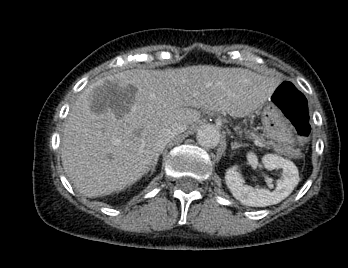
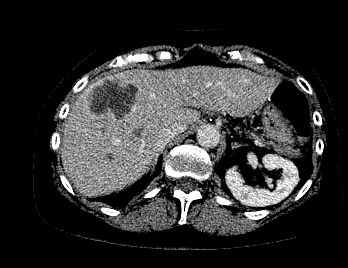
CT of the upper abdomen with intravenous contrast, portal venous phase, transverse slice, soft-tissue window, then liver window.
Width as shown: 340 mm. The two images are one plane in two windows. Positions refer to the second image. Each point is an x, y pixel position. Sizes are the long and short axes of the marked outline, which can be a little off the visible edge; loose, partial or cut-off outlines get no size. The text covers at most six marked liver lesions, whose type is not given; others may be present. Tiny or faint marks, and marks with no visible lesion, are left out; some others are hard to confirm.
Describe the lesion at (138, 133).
Hypoattenuating, poorly enhancing lesion in the right lobe. This slice passes near its lower end. It measures about 55 HU against about 90 HU in the liver around it.
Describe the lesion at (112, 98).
Hypoattenuating, poorly enhancing mass lesion mainly in the right lobe, about 50 by 41 mm. Its attenuation is about 40 HU; the adjacent liver is about 90 HU.
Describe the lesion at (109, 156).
Hypoattenuating lesion in the right hepatic lobe, about 7 mm. It is too small to characterize.